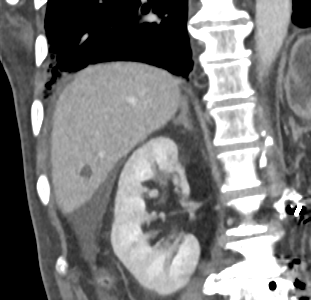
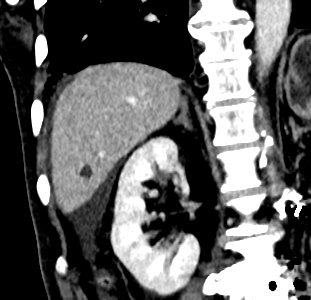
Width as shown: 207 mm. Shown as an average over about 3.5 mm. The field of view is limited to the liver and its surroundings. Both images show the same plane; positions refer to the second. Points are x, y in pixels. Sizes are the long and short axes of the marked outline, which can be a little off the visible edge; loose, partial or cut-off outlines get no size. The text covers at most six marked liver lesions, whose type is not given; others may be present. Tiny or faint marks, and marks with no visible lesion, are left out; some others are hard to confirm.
Abdominal CT, portal venous phase, coronal reconstruction, soft-tissue window, then liver window.
On this image: There is a hypoattenuating focal lesion in the right lobe, measuring about 10 x 8 mm. Its attenuation is about 15 HU; the adjacent liver is about 90 HU. It is well defined. It lies at (86, 173).
Summary: Hypoattenuating focal lesion in the right lobe, up to 1.0 cm here.